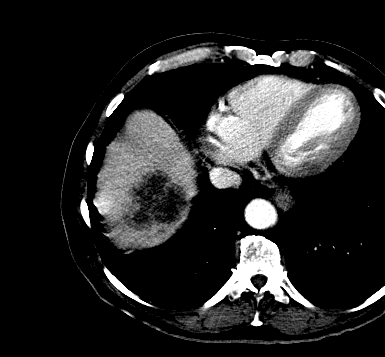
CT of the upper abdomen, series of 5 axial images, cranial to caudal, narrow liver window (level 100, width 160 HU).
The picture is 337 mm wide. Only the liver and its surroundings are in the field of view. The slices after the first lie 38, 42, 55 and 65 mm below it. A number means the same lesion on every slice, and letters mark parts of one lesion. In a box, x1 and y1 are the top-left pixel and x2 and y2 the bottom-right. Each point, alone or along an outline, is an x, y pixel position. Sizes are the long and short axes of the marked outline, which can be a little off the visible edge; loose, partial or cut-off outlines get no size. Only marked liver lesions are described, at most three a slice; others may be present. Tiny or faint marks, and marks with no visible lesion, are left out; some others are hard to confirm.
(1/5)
(1) There is a round hypoattenuating lesion in the right lobe, measuring about 57 by 49 mm. Its attenuation is about 40 HU; the adjacent liver is about 105 HU. Location on the image: x1=126 y1=170 x2=186 y2=228.
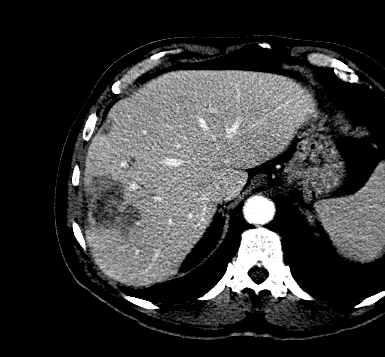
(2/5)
This slice shows at least two marked liver lesions. (2) Hypoattenuating mass lesion, 56 by 39 mm, in the right liver lobe, within x1=85 y1=176 x2=140 y2=232. (3) 13 by 8 mm ovoid hypoattenuating lesion in the right hepatic lobe, anteriorly, within x1=101 y1=122 x2=112 y2=134. Lesion 2 is hypoattenuating to the liver parenchyma by about 40 HU (70 versus 110 HU).
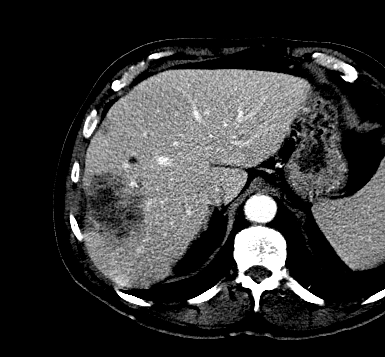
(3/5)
At least two marked liver lesions are seen on this slice. (2) 62 by 54 mm round hypoattenuating lesion in the right liver lobe, within x1=84 y1=173 x2=143 y2=239. (4) Hypoattenuating lesion, 7 mm, in the right hepatic lobe, within x1=129 y1=157 x2=136 y2=163. Lesion 4 is too small to characterize. Lesion 2's attenuation is about 65 HU; the adjacent liver is about 105 HU.
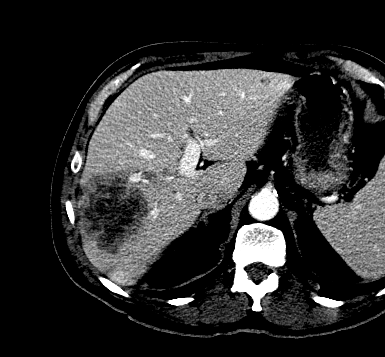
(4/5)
This slice shows two marked liver lesions. (2) 72 by 60 mm hypoattenuating mass in the right lobe, within x1=80 y1=172 x2=148 y2=253. (5) Hypoattenuating lesion, 6 mm, in the left lobe, within x1=261 y1=78 x2=267 y2=83. At this size, lesion 5 is too small to characterize. Lesion 2 is hypoattenuating to the liver parenchyma by about 55 HU (50 versus 105 HU).
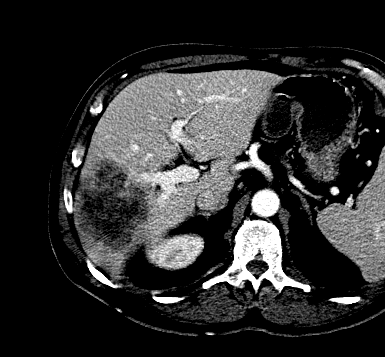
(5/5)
(2) This slice shows a hypoattenuating mass lesion in the right hepatic lobe, about 81 by 64 mm. Its attenuation is about 50 HU; the adjacent liver is about 105 HU. Position: x1=77 y1=159 x2=148 y2=250.
Impression: These slices show five marked liver lesions in both lobes. The largest has a longest axial diameter of 83 mm over all slices, spans 95 mm from top to bottom and holds about 180 mL.